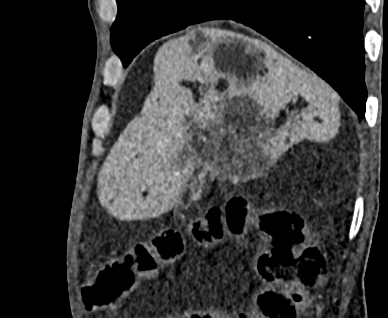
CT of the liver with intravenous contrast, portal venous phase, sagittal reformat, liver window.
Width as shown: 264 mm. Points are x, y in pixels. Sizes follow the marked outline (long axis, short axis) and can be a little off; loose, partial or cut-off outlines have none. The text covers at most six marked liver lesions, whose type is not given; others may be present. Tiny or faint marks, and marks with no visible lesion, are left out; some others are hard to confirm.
On this image: Two marked liver lesions are seen on this plane. (1) Hypoattenuating mass, 76 by 58 mm, in the right hepatic lobe, at (230, 140). (2) Lobulated hypoattenuating mass, 58 by 30 mm overall, in the right hepatic lobe, at (239, 60). Lesion 1 measures about 50 HU against about 90 HU in the liver around it. It is partially enhancing, ranging from about 25 to 85 HU.
IMPRESSION: Two liver lesions in the right lobe, the largest 7.6 cm on this plane.